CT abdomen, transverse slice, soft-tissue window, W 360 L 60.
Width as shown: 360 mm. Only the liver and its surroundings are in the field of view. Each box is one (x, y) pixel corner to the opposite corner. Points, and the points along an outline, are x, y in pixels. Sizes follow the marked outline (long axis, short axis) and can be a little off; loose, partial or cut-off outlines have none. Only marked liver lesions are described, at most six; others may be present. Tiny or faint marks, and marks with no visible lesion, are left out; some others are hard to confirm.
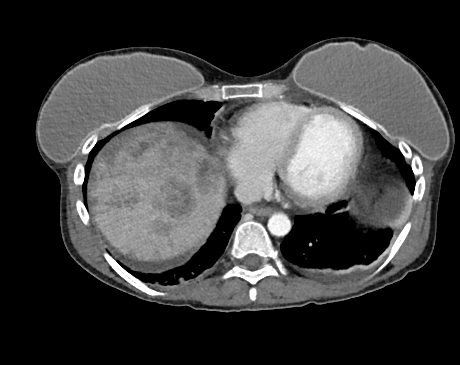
On this image: There are four marked areas on this slice; they are parts of three liver lesions. (1a) Large hypoattenuating part, mostly in the right hepatic lobe, at (176, 199). (1b) Hypoattenuating part in the right hepatic lobe, at (136, 150). (2) Hypoattenuating focal lesion in the right liver lobe, at (127, 199). (3) Hypoattenuating focal lesion in the right lobe, at (109, 153). It is larger on the slices below. Part 1a's attenuation is about 60 HU; the adjacent liver is about 90 HU. Its outline is notched, as when neighboring lesions touch.
IMPRESSION: Multiple liver lesions in the right lobe. All are hypoattenuating to the liver.